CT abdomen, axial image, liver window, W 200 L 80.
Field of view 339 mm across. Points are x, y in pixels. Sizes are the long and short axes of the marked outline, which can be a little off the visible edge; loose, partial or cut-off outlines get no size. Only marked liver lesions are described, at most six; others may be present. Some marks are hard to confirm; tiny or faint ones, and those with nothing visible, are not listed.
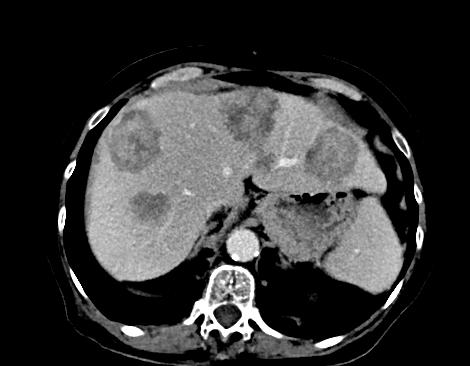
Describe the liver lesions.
Four focal liver lesions are marked on this slice. (1) Lobulated hypoattenuating lesion in the left hepatic lobe, 63 x 42 mm overall, at (249, 115). (2) Hypoattenuating lesion, 46 x 41 mm, in the liver, at (133, 142). (3) Rounded hypoattenuating lesion, 44 x 38 mm, in the left lobe, at (332, 158). (4) 29 x 23 mm hypoattenuating lesion in the liver, at (148, 207).
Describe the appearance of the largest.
Lesion 1 measures about 70 HU against about 100 HU in the liver around it. It may consist of adjoining lesions.